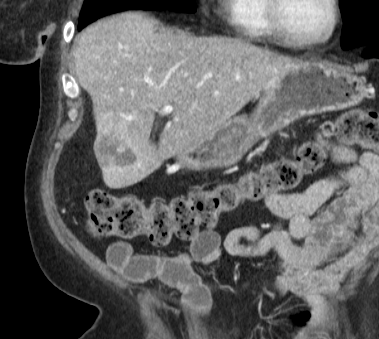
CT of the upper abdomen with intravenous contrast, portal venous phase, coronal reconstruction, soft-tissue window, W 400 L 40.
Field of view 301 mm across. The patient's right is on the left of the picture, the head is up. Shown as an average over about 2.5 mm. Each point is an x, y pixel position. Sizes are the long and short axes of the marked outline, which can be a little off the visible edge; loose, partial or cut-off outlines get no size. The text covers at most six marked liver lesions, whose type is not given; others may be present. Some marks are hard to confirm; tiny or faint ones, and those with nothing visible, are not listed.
{"findings": "This plane shows a hypoattenuating mass in the right liver lobe, subcapsular, about 34 by 27 mm.", "appearance": "Its attenuation is about 60 HU; the adjacent liver is about 115 HU. It enhances only in part, measuring from about 30 to 105 HU.", "impression": "Hypoattenuating mass in the right liver lobe, 3.4 cm on this plane."}